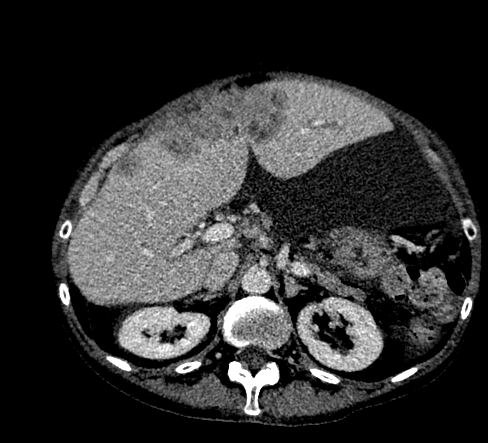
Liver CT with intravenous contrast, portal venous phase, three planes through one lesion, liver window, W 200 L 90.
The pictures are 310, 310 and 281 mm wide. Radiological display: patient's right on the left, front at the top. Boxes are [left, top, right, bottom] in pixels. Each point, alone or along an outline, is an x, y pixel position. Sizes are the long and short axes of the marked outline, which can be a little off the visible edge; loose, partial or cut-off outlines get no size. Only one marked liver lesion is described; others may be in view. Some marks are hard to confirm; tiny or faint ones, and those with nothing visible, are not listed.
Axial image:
A hypoattenuating lesion is seen mostly in the left hepatic lobe; it measures about 84 x 32 mm overall on this slice. Its attenuation is about 75 HU; the adjacent liver is about 105 HU. It could be a cluster of lesions or two adjacent lesions that have merged. Its bounding box is [162, 89, 285, 159].
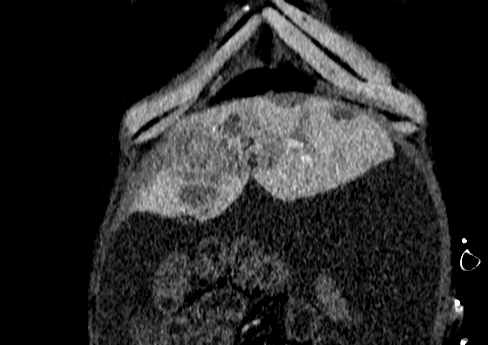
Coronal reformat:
Location on the image: (201, 155).
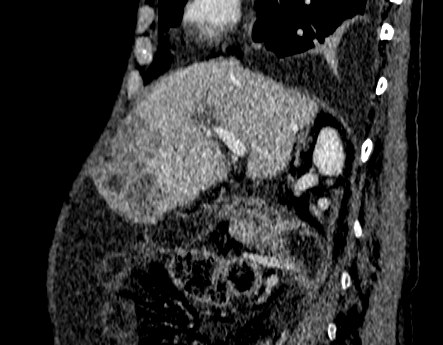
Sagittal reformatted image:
67 x 36 mm overall. It lies within [96, 115, 163, 218].
Conclusion: Hypoattenuating lesion mostly in the left hepatic lobe.